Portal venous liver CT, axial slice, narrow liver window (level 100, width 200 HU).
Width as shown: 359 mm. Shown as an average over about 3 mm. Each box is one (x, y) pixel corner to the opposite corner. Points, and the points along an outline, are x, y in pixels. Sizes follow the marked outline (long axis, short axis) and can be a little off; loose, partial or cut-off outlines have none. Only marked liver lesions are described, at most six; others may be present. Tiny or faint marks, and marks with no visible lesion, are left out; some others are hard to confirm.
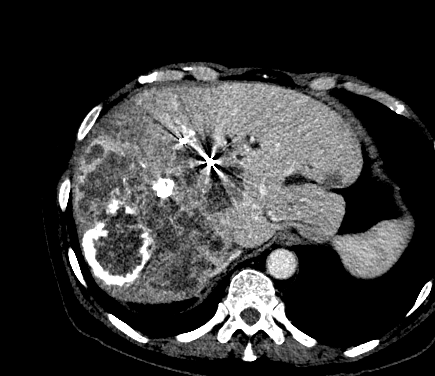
- Findings: At least two marked liver lesions are seen on this slice. (1) Large heterogeneous mass mainly in the right lobe, subcapsular, at (147, 238). (2) 1.7 x 1.3 cm ovoid hypoattenuating lesion in the left hepatic lobe, within (322, 172) to (341, 188).
- Appearance: Lesion 1 may consist of adjoining lesions. It contains markedly hyperattenuating material (over 500 HU) at (88, 246).
- Impression: Multiple liver lesions in both lobes.